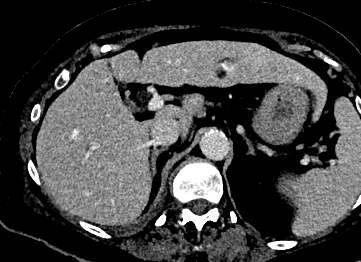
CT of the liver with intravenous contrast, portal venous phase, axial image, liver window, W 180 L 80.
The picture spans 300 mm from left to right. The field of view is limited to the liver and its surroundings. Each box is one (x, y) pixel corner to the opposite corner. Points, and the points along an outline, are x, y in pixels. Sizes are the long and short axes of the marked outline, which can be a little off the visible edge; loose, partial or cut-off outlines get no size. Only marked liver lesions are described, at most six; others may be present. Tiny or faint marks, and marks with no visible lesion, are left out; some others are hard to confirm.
On this image: A hypoattenuating lesion is seen in the left lobe. This slice passes near its lower end. It lies at (221, 73).
Impression: Hypoattenuating lesion in the left lobe on this slice.